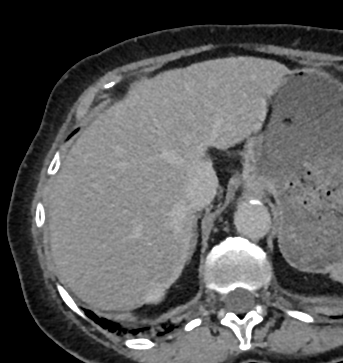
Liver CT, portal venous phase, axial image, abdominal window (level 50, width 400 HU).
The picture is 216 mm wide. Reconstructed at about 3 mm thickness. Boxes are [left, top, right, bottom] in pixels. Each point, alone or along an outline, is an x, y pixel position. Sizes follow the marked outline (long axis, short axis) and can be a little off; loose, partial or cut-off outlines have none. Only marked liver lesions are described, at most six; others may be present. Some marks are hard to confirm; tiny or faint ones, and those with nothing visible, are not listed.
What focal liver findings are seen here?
This slice shows a hyperattenuating lesion in the right lobe, posteriorly. It is larger on the slices below.
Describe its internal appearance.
It is hyperattenuating to the liver parenchyma by about 45 HU (115 versus 70 HU).
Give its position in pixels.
It lies at (157, 294).